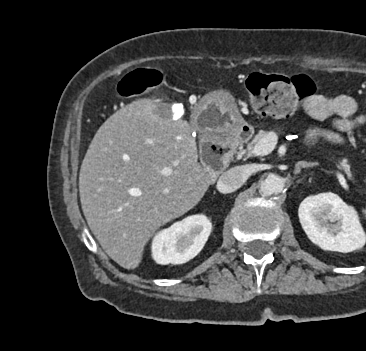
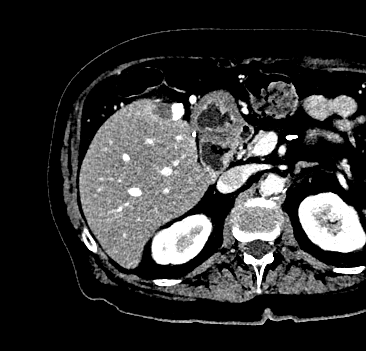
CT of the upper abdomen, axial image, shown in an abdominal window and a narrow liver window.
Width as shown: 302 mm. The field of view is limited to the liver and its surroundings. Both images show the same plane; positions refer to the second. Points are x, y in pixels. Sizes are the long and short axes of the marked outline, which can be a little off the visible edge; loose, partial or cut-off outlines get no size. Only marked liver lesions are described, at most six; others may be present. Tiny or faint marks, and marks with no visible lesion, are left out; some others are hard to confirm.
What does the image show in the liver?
Round hypoattenuating lesion in the right hepatic lobe, toward the front, about 1.6 x 1.4 cm.
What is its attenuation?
It measures about 45 HU against about 85 HU in the liver around it.